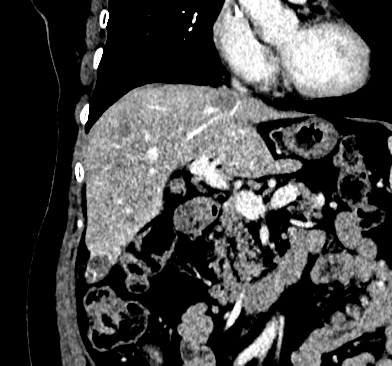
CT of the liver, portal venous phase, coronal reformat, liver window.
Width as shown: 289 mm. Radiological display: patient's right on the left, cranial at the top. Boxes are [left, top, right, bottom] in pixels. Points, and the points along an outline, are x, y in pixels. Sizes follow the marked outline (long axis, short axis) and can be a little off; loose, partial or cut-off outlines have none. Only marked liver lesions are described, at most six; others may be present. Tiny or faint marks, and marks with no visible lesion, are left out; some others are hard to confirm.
{"findings": "This plane shows four marked liver lesions. (1) 19 by 17 mm round hypoattenuating focal lesion in the liver, within [211, 89, 235, 110]. (2) Hypoattenuating, poorly enhancing focal lesion in the right hepatic lobe, abutting the liver capsule, at (99, 265). This plane passes near its edge. (3) Hypoattenuating lesion in the right liver lobe, at (125, 128). This plane passes near its edge. (4) Hypoattenuating lesion, 8 by 6 mm, in the right hepatic lobe, within [125, 214, 134, 222].", "appearance": "Lesion 1's attenuation is about 70 HU; the adjacent liver is about 95 HU.", "impression": "Four liver lesions, the largest 1.9 cm on this plane. All are hypoattenuating to the liver."}